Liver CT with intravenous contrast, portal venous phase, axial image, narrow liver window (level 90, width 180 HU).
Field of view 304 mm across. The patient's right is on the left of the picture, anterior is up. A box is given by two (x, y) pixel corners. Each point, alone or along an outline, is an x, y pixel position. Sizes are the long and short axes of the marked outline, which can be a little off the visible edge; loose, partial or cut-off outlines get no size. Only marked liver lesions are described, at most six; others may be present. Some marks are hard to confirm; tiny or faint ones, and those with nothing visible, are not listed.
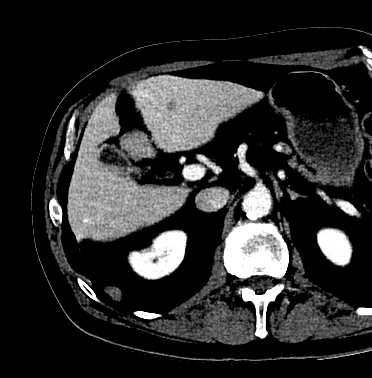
FINDINGS: A hypoattenuating lesion is seen in the liver; it measures about 8 by 6 mm on this slice. It is too small to characterize. Its outline runs through (171, 101) (174, 102) (175, 105) (172, 109) (169, 109) (167, 106) (168, 103).
Conclusion: Hypoattenuating lesion in the liver, 8 mm on this slice.